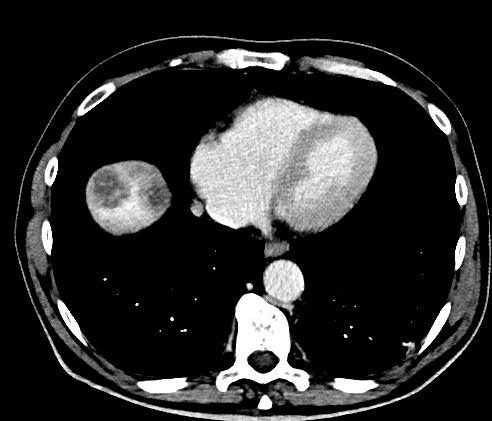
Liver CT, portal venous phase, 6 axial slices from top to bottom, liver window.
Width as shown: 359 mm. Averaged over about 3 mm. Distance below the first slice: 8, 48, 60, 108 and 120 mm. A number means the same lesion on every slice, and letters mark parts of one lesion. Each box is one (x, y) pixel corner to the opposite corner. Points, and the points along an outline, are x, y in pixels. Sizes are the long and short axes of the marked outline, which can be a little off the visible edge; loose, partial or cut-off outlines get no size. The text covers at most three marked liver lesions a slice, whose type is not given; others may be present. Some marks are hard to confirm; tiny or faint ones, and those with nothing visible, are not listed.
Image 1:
(1) Large hypoattenuating mass mainly in the right lobe. This slice passes near its upper end. Its attenuation is about 75 HU; the adjacent liver is about 110 HU. It shows heterogeneous contrast enhancement, from about 45 to 110 HU. It lies at (112, 185).
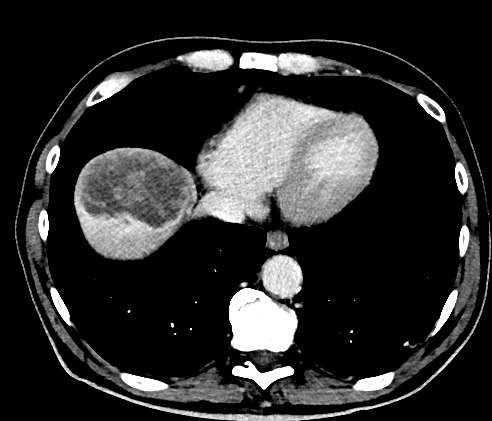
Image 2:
(1) A large hypoattenuating, poorly enhancing lesion is seen mostly in the right hepatic lobe. Its attenuation is about 55 HU; the adjacent liver is about 105 HU. Position: (127, 179).
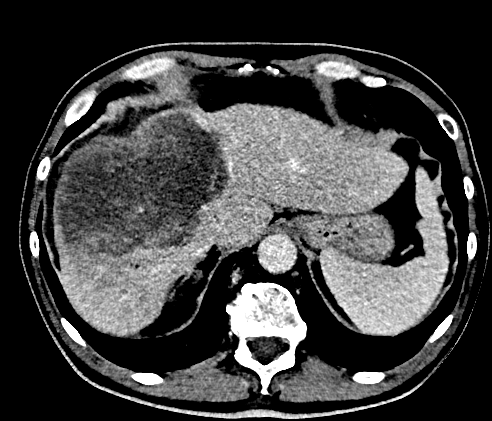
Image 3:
(1) There is a hypoattenuating, poorly enhancing mass lesion mainly in the right lobe, measuring about 13.7 x 9.4 cm. It measures about 35 HU against about 85 HU in the liver around it. Location on the image: (56, 113) to (227, 255).
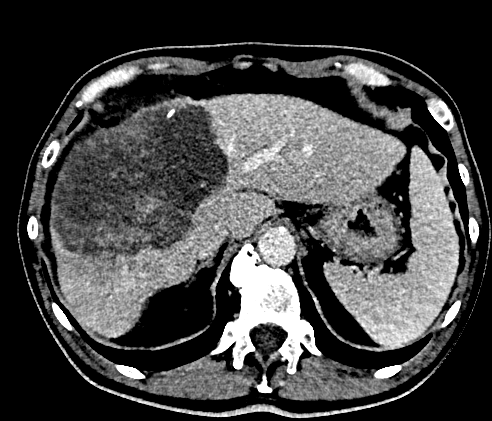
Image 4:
(1) This slice shows a poorly enhancing, hypoattenuating mass mostly in the right hepatic lobe, about 14.4 x 10.1 cm. It is hypoattenuating to the liver parenchyma by about 50 HU (35 versus 85 HU). Location on the image: (53, 104) to (227, 257).
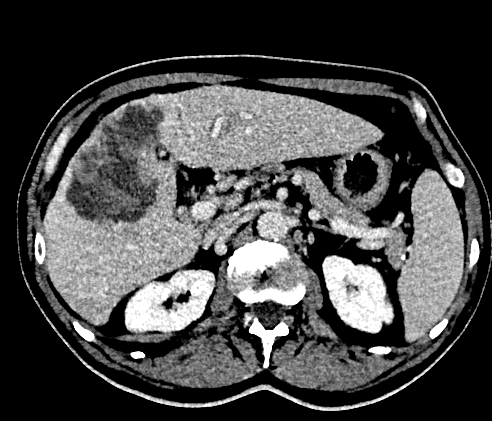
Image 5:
(1) Lobulated hypoattenuating mass lesion in the right liver lobe, about 9.6 x 6.5 cm overall. It is hypoattenuating to the liver parenchyma by about 55 HU (40 versus 95 HU). It could be a cluster of lesions or two adjacent lesions that have merged. Location on the image: (67, 107) to (161, 222).
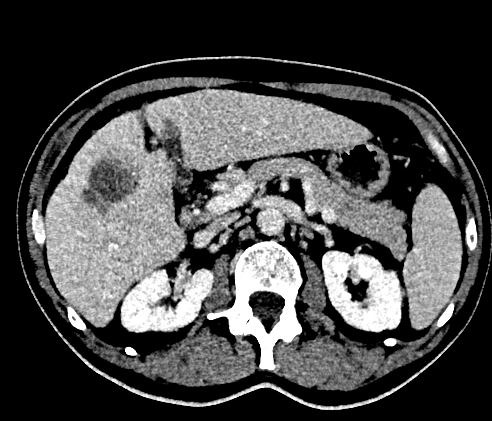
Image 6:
(1) This slice shows a poorly enhancing, hypoattenuating lesion in the right lobe. It is larger on the slices above. It is hypoattenuating to the liver parenchyma by about 50 HU (45 versus 95 HU). It lies at (109, 181).
Summary: The scan holds one marked liver lesion in the right lobe.